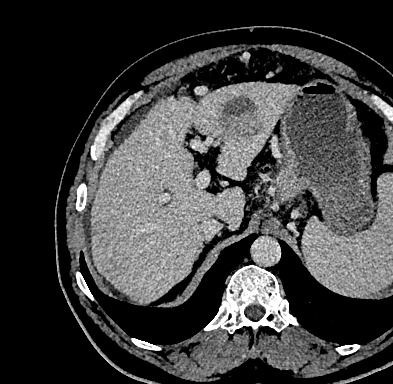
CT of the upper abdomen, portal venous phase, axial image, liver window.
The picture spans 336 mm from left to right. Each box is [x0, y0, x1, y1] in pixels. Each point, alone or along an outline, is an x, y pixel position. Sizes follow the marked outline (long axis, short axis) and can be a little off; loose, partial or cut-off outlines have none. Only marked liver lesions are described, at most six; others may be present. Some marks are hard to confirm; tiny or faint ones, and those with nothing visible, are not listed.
FINDINGS: Rounded hypoattenuating mass in the left hepatic lobe, about 39 x 36 mm. It measures about 55 HU against about 80 HU in the liver around it. Outline: 239,96 248,98 253,102 256,108 256,113 262,124 262,127 255,134 249,136 231,135 225,132 219,124 219,117 222,106 226,101.
Impression: Rounded hypoattenuating mass in the left hepatic lobe, up to 3.9 cm here.